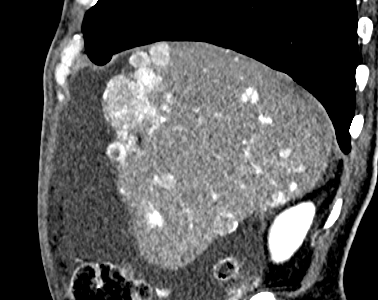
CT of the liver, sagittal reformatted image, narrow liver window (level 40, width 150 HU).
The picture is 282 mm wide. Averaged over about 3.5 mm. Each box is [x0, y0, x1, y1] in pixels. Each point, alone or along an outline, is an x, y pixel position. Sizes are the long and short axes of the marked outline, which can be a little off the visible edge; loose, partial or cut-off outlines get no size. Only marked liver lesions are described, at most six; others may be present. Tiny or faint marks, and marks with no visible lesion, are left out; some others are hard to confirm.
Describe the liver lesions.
Ten marked liver lesions are seen on this plane. (1) Large hyperattenuating mass lesion, mainly in the right lobe, at (141, 124). (2) 17 x 16 mm round slightly hyperattenuating lesion in the right lobe, within [215, 213, 237, 232]. (3) 15 x 14 mm round hyperattenuating lesion in the right lobe, within [241, 87, 259, 102]. (4) Oval hyperattenuating lesion, 16 x 12 mm, in the right lobe, within [155, 176, 173, 189]. (5) Hyperattenuating lesion, 13 x 10 mm, in the right hepatic lobe, within [149, 213, 161, 227]. (6) Hyperattenuating focal lesion, 13 x 9 mm, in the right liver lobe, toward the back, within [270, 194, 284, 205].
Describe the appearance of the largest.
Lesion 1 measures about 70 HU against about 45 HU in the liver around it. It is heterogeneous, ranging from about 35 to 105 HU. It could be a cluster of lesions or two adjacent lesions that have merged.